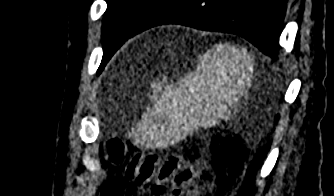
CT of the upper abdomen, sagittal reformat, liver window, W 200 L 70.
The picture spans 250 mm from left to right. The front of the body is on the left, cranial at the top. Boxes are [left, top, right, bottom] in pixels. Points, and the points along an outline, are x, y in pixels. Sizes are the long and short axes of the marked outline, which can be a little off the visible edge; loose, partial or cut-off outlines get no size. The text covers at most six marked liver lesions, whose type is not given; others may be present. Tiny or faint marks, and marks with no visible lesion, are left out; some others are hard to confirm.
{"findings": "A mildly hypoattenuating lesion is seen in the right lobe.", "appearance": "Its attenuation is about 65 HU; the adjacent liver is about 80 HU.", "position": "(156, 122).", "impression": "Mildly hypoattenuating lesion in the right lobe."}